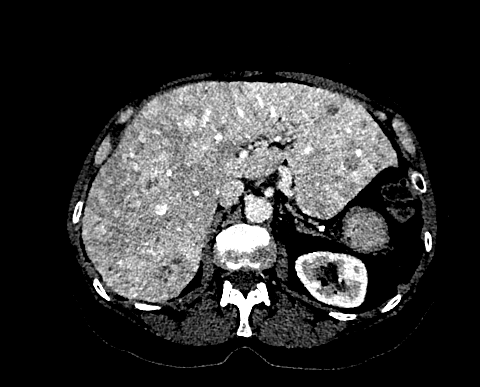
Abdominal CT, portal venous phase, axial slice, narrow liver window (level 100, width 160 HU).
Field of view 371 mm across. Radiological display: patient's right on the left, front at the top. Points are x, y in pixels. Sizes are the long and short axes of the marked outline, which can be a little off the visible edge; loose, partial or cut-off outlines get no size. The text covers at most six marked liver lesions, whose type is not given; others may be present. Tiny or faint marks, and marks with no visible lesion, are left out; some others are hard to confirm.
FINDINGS: At least five marked liver lesions are seen on this slice. (1) Hypoattenuating lesion, in the right lobe, posteriorly, at (177, 269). (2) Hypoattenuating focal lesion, in the left hepatic lobe, at (350, 161). (3) Oval hypoattenuating focal lesion, 1.1 x 0.9 cm, in the left hepatic lobe, at (331, 109). (4) Hypoattenuating focal lesion in the right liver lobe, at (148, 184). (5) Hypoattenuating focal lesion, 0.4 cm, in the right hepatic lobe, toward the back, at (110, 268). Lesion 5 is too small to characterize. Lesion 1 measures about 105 HU against about 125 HU in the liver around it. It shows heterogeneous contrast enhancement, from about 65 to 130 HU.
Summary: Multiple liver lesions in both lobes. All are hypoattenuating to the liver.